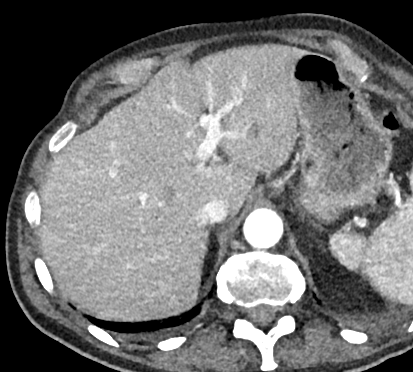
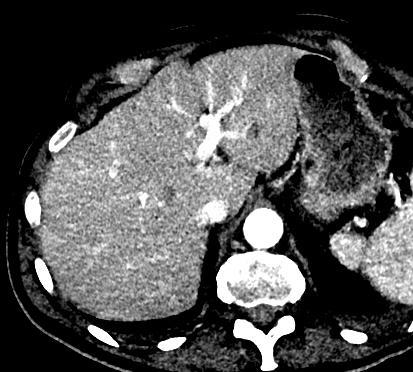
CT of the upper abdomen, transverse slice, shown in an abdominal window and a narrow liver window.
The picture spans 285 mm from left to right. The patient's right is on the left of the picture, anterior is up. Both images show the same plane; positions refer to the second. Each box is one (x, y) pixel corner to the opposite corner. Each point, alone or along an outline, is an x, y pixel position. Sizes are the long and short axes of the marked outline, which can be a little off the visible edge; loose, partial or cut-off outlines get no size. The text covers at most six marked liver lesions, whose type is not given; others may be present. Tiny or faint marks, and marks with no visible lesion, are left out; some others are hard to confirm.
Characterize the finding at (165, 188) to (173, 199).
Hypoattenuating focal lesion in the right hepatic lobe, about 0.8 x 0.6 cm.
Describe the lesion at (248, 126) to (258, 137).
Hypoattenuating focal lesion in the left lobe, about 0.8 cm. It is too small to characterize.